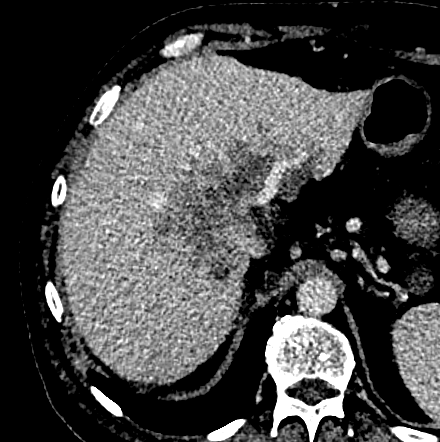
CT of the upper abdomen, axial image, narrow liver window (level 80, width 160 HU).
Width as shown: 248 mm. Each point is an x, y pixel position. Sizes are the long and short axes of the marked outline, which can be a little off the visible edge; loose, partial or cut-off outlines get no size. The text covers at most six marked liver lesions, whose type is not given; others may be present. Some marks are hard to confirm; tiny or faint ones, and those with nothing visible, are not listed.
There is a large lobulated hypoattenuating lesion in the liver, subcapsular. It is hypoattenuating to the liver parenchyma by about 30 HU (65 versus 95 HU). Its attenuation is heterogeneous, from about 30 to 110 HU. It could be a cluster of lesions or two adjacent lesions that have merged. Position: (203, 214).